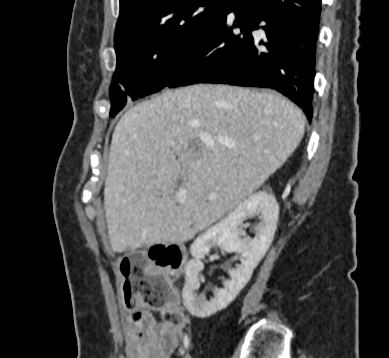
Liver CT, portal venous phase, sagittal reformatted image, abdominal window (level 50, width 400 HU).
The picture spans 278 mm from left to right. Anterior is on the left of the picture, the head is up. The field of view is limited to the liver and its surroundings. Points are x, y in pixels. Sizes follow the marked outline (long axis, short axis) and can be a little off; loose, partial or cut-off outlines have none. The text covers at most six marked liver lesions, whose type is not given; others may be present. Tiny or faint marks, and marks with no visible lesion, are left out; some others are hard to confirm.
There is a rounded hypoattenuating focal lesion in the right hepatic lobe, measuring about 17 x 16 mm. Its attenuation is about 70 HU; the adjacent liver is about 105 HU.